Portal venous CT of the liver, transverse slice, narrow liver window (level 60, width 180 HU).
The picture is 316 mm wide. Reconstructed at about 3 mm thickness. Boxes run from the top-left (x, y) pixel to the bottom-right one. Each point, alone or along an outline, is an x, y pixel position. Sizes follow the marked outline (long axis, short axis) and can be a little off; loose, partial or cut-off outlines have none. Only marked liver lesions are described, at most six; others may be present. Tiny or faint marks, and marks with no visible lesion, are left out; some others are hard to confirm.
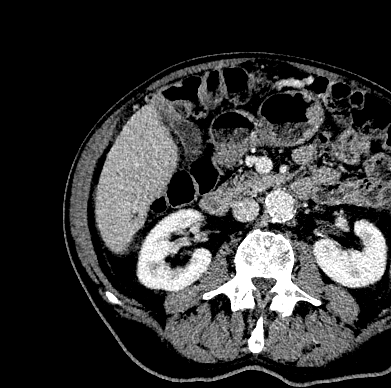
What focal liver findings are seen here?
There is a hypoattenuating lesion in the right liver lobe.
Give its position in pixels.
Location on the image: (135, 217).